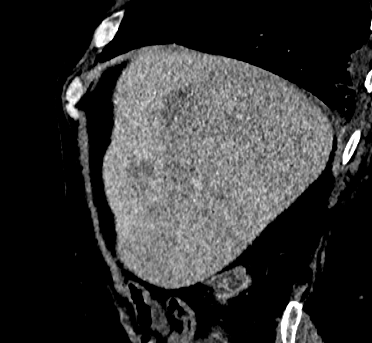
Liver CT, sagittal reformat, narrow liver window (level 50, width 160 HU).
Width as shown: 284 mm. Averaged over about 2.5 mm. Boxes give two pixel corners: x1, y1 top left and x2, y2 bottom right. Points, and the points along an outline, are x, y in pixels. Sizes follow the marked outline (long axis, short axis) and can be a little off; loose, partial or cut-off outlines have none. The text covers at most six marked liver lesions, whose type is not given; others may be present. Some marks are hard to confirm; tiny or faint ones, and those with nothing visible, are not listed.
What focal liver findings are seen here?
Two marked liver lesions are seen on this plane. (1) Faintly hypoattenuating lesion in the right hepatic lobe, at (179, 116). (2) Slightly hypoattenuating mass lesion in the right hepatic lobe, at (138, 172).
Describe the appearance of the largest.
Lesion 1 measures about 45 HU against about 60 HU in the liver around it.